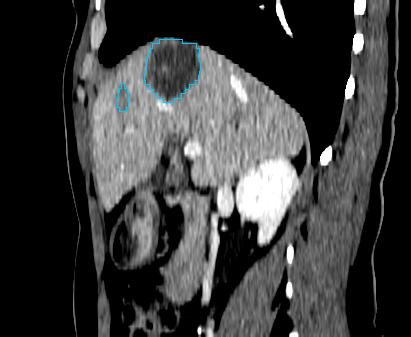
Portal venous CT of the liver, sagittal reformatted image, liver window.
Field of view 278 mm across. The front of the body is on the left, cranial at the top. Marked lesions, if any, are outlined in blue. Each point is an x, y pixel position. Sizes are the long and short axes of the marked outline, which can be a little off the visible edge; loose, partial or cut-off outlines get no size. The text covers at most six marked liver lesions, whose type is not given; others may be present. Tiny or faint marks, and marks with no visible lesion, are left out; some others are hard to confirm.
{"findings": "Two focal liver lesions are marked on this plane. (1) 44 by 37 mm poorly enhancing, hypoattenuating lesion in the liver, subcapsular, at (172, 66). (2) Hypoattenuating lesion, 18 by 7 mm, in the liver, at (123, 99).", "appearance": "Lesion 1's attenuation is about 45 HU; the adjacent liver is about 110 HU.", "impression": "Multiple liver lesions, up to 4.4 cm here."}